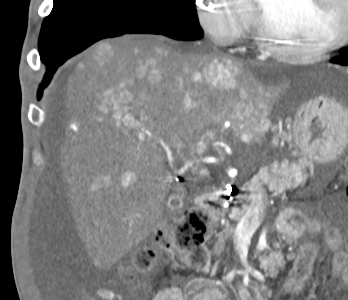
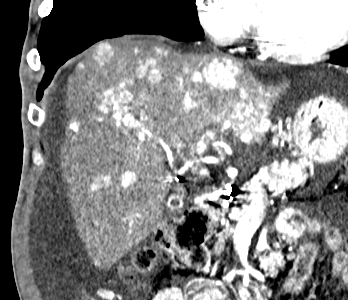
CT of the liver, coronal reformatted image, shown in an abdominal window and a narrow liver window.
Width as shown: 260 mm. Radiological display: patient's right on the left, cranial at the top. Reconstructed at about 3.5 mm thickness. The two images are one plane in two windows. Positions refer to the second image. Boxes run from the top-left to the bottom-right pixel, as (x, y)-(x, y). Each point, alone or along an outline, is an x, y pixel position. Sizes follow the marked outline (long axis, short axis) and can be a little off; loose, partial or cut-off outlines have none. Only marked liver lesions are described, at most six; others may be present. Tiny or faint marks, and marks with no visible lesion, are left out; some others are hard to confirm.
- Findings: This plane shows at least four marked areas, which belong to at least three liver lesions. (1a) Large hyperattenuating part in the liver, at (237, 108). (1b) 19 by 16 mm hyperattenuating part in the right hepatic lobe, abutting the liver capsule, within (93, 42)-(115, 63). (2) 16 by 12 mm ovoid hyperattenuating lesion in the right liver lobe, within (91, 176)-(110, 189). (3) 13 by 10 mm oval hyperattenuating lesion in the right liver lobe, within (120, 172)-(135, 185).
- Impression: Multiple liver lesions in both lobes. All are hyperattenuating to the liver.